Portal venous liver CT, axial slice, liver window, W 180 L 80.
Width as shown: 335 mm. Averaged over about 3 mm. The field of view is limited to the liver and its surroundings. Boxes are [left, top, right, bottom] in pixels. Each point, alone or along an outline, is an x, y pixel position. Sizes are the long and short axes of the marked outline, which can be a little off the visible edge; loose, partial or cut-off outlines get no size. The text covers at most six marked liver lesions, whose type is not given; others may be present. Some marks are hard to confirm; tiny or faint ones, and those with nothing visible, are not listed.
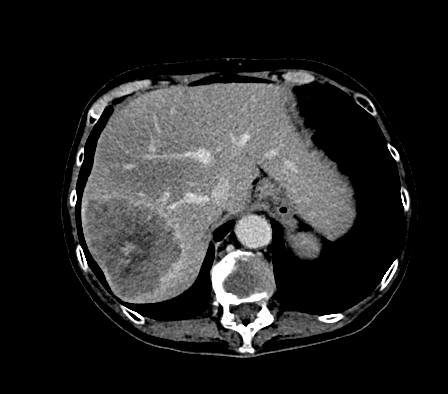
- Findings: Poorly enhancing, hypoattenuating lesion in the right liver lobe, abutting the liver capsule, about 83 by 59 mm.
- Appearance: Its attenuation is about 60 HU; the adjacent liver is about 90 HU.
- Position: Its bounding box is [84, 199, 179, 297].
- Impression: Poorly enhancing, hypoattenuating lesion in the right liver lobe, up to 8.3 cm here.